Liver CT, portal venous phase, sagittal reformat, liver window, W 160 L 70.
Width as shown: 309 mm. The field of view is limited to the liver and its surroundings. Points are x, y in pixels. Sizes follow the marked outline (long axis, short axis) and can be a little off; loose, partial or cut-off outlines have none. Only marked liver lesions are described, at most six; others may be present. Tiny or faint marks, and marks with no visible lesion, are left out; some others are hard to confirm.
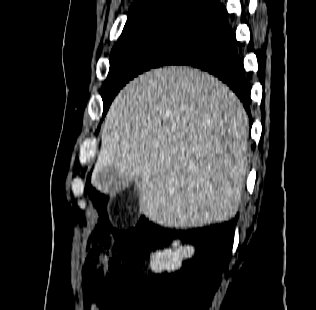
A hypoattenuating lesion is seen in the right hepatic lobe. It is hypoattenuating to the liver parenchyma by about 25 HU (65 versus 90 HU). Position: (108, 178).